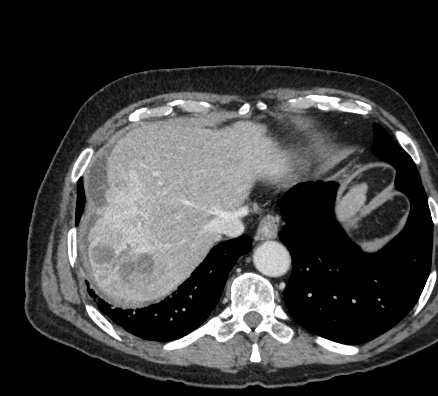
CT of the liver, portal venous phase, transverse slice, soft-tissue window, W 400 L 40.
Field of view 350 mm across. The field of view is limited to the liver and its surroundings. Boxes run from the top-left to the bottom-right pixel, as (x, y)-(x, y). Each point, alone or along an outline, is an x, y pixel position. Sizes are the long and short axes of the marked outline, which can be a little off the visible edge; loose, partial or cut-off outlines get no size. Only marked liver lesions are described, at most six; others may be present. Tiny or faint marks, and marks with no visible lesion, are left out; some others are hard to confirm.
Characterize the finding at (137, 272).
Hypoattenuating mass lesion in the right hepatic lobe, posteriorly. It measures about 60 HU against about 105 HU in the liver around it. It enhances only in part, measuring from about 35 to 95 HU.
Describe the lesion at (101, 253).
Round hypoattenuating, poorly enhancing focal lesion in the right hepatic lobe, toward the back, about 20 x 17 mm. It measures about 50 HU against about 105 HU in the liver around it.